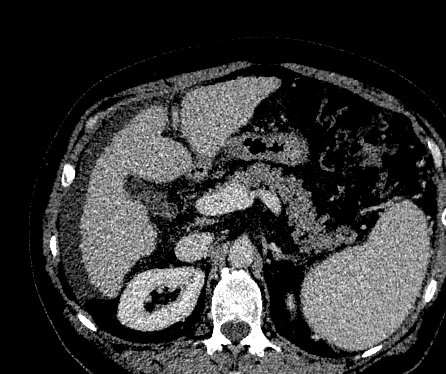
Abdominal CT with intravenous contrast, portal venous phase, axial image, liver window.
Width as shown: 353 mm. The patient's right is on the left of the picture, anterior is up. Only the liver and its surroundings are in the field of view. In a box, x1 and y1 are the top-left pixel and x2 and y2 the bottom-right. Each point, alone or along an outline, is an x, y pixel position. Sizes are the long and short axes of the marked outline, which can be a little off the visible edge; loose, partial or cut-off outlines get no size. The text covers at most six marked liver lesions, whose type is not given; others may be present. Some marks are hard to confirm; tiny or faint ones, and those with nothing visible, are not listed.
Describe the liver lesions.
This slice shows a hypoattenuating lesion in the left liver lobe, about 0.4 cm. At this size it is too small to characterize.
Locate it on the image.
Location on the image: x1=216 y1=123 x2=219 y2=126.